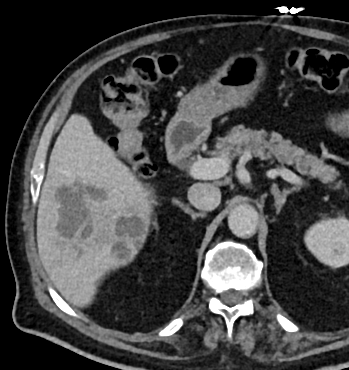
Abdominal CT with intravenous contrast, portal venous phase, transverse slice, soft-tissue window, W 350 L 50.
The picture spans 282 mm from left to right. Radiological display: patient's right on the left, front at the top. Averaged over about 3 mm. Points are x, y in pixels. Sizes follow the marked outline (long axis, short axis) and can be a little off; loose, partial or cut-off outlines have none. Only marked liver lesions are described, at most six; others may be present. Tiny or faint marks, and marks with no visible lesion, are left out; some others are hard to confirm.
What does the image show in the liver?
This slice shows a large lobulated hypoattenuating lesion in the right lobe.
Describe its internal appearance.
It is hypoattenuating to the liver parenchyma by about 45 HU (50 versus 95 HU). It enhances only in part, measuring from about 25 to 85 HU. It could be a cluster of lesions or two adjacent lesions that have merged.
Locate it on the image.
Location on the image: (84, 223).